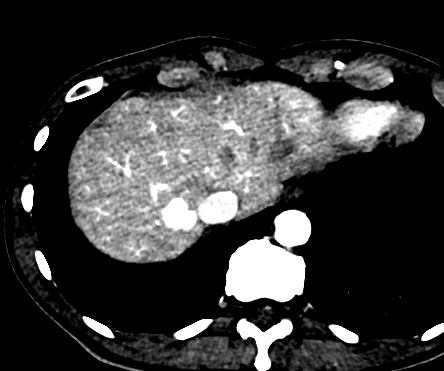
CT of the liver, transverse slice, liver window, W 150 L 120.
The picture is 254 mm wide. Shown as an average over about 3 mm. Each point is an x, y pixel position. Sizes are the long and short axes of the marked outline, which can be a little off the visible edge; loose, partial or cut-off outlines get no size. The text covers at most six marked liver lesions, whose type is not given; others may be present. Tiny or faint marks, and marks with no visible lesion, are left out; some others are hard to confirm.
{"findings": "There is a markedly hyperattenuating focal lesion mainly in the right lobe, measuring about 2.2 x 1.8 cm.", "impression": "Markedly hyperattenuating focal lesion mainly in the right lobe, up to 2.2 cm here."}